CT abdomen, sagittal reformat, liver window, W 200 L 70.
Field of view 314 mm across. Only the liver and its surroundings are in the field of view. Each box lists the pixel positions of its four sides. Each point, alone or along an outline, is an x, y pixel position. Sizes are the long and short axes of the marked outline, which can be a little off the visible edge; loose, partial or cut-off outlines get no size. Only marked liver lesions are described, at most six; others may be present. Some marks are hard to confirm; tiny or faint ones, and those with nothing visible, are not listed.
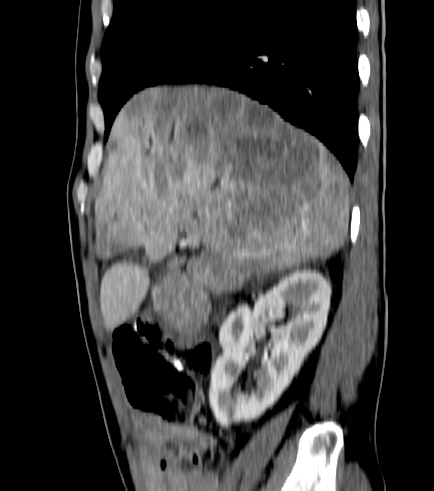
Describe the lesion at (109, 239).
Lobulated slightly hypoattenuating focal lesion in the liver. Its attenuation is about 70 HU; the adjacent liver is about 85 HU. Its outline is notched, as when neighboring lesions touch.
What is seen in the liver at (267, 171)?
Large hypoattenuating lesion mainly in the right lobe, subcapsular. It measures about 60 HU against about 80 HU in the liver around it. It could be a cluster of lesions or two adjacent lesions that have merged.
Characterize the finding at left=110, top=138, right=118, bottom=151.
Hypoattenuating lesion in the liver, about 10 x 7 mm. It measures about 60 HU against about 95 HU in the liver around it.